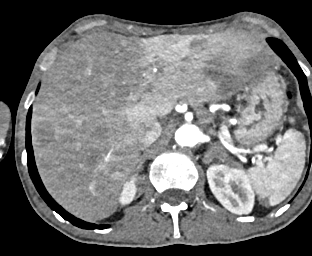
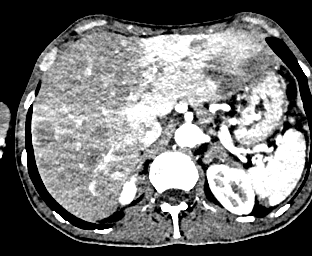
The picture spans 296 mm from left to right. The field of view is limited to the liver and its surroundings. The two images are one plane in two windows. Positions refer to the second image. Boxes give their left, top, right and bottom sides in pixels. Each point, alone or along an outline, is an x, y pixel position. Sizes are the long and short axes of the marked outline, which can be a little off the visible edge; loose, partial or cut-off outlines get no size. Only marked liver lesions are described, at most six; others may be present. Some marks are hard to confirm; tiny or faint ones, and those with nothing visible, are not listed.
Abdominal CT, axial image, shown in an abdominal window and a narrow liver window.
Findings: This slice shows three marked liver lesions. (1) Hypoattenuating mass in the left lobe, 6.9 x 4.3 cm overall, outline (263, 49) (266, 50) (271, 55) (273, 63) (264, 77) (256, 84) (240, 87) (227, 97) (220, 96) (217, 93) (216, 85) (211, 80) (207, 79) (202, 73) (202, 68) (205, 61) (212, 56) (224, 53) (229, 58) (231, 69) (233, 71) (235, 71) (236, 65) (241, 59). (2) Hypoattenuating lesion, 2.4 x 2.0 cm, in the right hepatic lobe, outline (41, 122) (48, 122) (54, 131) (54, 140) (50, 144) (45, 146) (40, 145) (37, 141) (35, 134) (35, 128). (3) Focal lesion in the left liver lobe, at (196, 44). Lesion 1's attenuation is about 60 HU; the adjacent liver is about 105 HU. It could be a cluster of lesions or two adjacent lesions that have merged.
IMPRESSION: Multiple liver lesions in both lobes, up to 6.9 cm here.